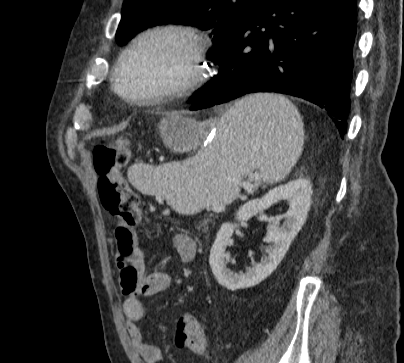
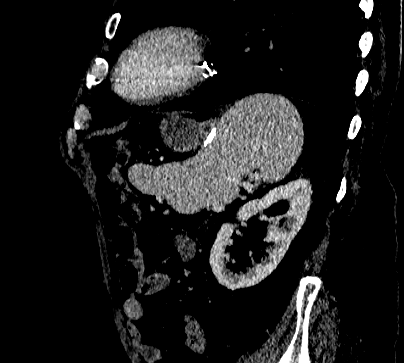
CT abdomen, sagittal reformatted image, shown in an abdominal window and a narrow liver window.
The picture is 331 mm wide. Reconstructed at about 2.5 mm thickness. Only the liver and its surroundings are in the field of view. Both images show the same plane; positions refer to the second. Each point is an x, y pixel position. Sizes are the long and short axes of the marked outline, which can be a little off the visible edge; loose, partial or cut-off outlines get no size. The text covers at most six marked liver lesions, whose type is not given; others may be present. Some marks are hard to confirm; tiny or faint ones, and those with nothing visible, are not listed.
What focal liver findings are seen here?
There is a lesion in the left hepatic lobe, measuring about 38 by 30 mm.